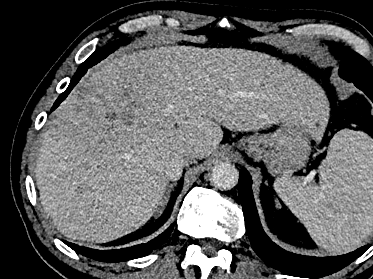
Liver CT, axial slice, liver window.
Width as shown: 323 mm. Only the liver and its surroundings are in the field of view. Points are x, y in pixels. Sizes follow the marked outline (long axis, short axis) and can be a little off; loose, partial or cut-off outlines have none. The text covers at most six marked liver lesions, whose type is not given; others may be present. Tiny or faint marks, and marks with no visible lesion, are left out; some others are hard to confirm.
Findings: At least three marked liver lesions are seen on this slice. (1) Mildly hypoattenuating focal lesion, in the right liver lobe, toward the front, at (83, 92). It is larger on the slices below. (2) Hypoattenuating focal lesion, 13 x 11 mm, in the right lobe, at (127, 117). (3) 10 x 8 mm rounded hypoattenuating lesion in the right lobe, at (111, 115). Lesion 1 is hypoattenuating to the liver parenchyma by about 15 HU (65 versus 80 HU).
IMPRESSION: Multiple liver lesions in the right lobe. All are hypoattenuating to the liver.